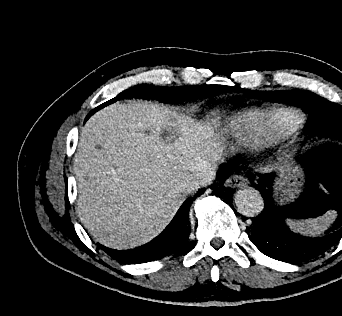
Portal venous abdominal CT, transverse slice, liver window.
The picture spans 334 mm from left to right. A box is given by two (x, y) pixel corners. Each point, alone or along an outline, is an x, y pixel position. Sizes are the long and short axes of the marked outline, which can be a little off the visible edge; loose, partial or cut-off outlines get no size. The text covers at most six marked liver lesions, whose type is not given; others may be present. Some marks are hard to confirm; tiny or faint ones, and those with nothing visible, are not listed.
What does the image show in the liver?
This slice shows at least four marked liver lesions. (1) 28 x 21 mm hypoattenuating lesion in the liver, outline (172, 116) (176, 119) (174, 123) (179, 127) (181, 134) (172, 143) (165, 143) (160, 139) (159, 136) (160, 129) (162, 126) (168, 124) (170, 122) (169, 119). (2) Hypoattenuating focal lesion, 7 mm, in the liver, within (144, 129)-(150, 134). (3) Hypoattenuating lesion, 6 mm, in the right liver lobe, outline (96, 145) (100, 145) (101, 148) (99, 149) (96, 148). (4) 3 mm hypoattenuating lesion in the right liver lobe, outline (85, 177) (87, 177) (87, 179) (85, 179). At this size, lesions 2, 3 and 4 are too small to characterize.
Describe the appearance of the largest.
Lesion 1's attenuation is about 70 HU; the adjacent liver is about 90 HU.